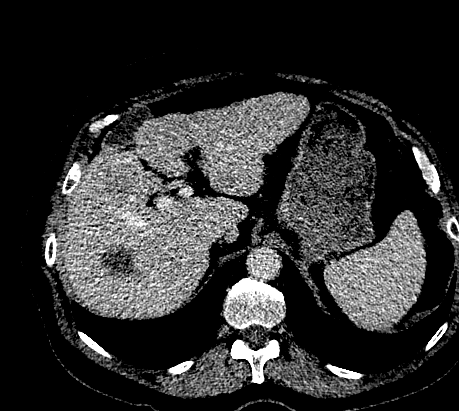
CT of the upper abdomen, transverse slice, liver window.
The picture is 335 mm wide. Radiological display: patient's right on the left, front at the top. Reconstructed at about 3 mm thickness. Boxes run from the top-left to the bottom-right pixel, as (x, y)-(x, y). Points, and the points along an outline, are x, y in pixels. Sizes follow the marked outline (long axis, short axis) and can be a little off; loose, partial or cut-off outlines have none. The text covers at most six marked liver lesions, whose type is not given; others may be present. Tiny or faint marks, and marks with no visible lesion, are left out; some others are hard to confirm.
- Findings: Oval hypoattenuating lesion in the right lobe, posteriorly. It is larger on the slices below.
- Appearance: It is hypoattenuating to the liver parenchyma by about 55 HU (30 versus 85 HU).
- Position: (119, 261).
- Impression: Oval hypoattenuating lesion in the right lobe.